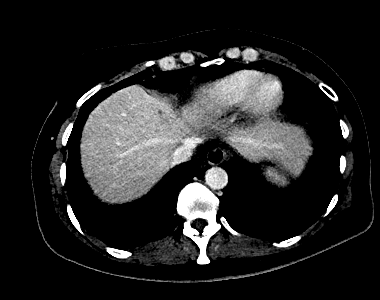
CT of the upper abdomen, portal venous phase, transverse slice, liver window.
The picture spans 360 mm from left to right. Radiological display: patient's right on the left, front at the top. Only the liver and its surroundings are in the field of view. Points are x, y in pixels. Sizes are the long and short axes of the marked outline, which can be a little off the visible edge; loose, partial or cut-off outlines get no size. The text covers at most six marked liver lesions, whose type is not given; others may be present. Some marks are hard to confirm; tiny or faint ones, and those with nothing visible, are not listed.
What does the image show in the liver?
There is a hypoattenuating lesion in the liver, measuring about 3 mm. It is too small to characterize.
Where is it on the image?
Location on the image: (160, 112).